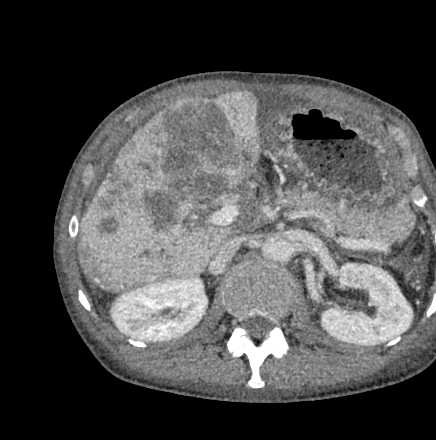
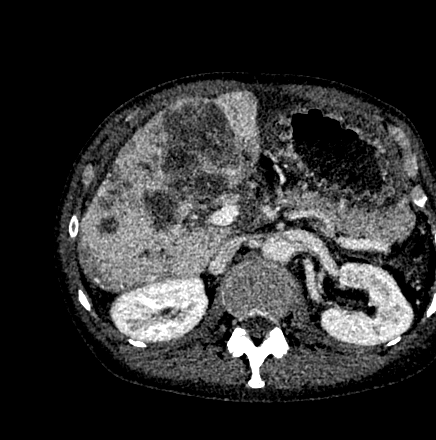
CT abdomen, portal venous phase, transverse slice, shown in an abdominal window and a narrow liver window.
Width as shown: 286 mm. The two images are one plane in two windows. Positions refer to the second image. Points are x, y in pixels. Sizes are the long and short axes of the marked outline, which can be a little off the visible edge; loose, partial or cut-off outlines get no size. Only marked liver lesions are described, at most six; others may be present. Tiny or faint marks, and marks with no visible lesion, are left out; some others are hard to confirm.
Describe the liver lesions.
One marked liver lesion appears as three separate parts on this slice. (1a) Lobulated hypoattenuating part, 92 by 65 mm overall, in the liver, at (198, 151). (1b) Hypoattenuating part, in the right hepatic lobe, at (118, 186). (1c) Poorly enhancing, hypoattenuating part, 14 by 12 mm, in the right liver lobe, at (109, 225).
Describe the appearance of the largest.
Part 1a is hypoattenuating to the liver parenchyma by about 55 HU (55 versus 110 HU). It is partially enhancing, ranging from about 30 to 100 HU. It may consist of adjoining lesions.